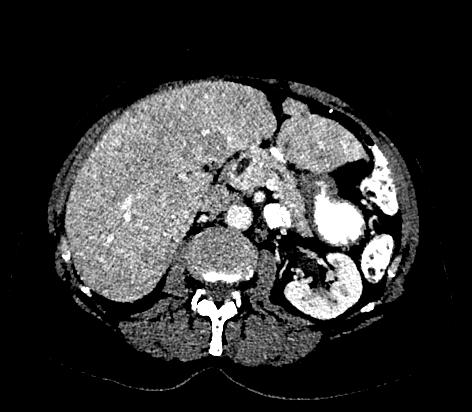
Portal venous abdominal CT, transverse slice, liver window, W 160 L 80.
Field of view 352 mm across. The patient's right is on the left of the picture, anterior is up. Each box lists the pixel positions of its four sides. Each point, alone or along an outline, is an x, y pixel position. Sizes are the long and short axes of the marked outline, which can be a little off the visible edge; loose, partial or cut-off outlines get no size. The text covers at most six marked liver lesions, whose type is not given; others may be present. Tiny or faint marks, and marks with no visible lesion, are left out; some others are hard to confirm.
FINDINGS: There is a rounded slightly hypoattenuating focal lesion in the left liver lobe, measuring about 18 by 17 mm. Its attenuation is about 90 HU; the adjacent liver is about 105 HU. Outline: (213, 134) (220, 135) (225, 140) (225, 148) (217, 156) (207, 154) (204, 149) (205, 138).
Summary: Rounded slightly hypoattenuating focal lesion in the left liver lobe, up to 1.8 cm here.